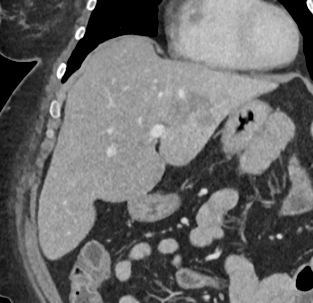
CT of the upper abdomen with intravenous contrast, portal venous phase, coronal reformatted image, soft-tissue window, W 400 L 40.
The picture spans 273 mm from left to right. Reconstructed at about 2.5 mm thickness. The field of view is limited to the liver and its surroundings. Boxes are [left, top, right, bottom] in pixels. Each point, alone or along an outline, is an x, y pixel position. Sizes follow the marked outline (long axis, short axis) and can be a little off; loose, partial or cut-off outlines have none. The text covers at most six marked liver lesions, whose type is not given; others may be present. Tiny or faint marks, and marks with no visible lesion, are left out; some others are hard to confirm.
Ovoid hypoattenuating mass in the left liver lobe, about 43 by 32 mm. It is hypoattenuating to the liver parenchyma by about 30 HU (70 versus 100 HU). Outline: 189,91 197,92 206,96 210,103 210,113 214,117 213,123 209,125 201,125 197,123 176,124 170,120 168,115 170,102 174,99 180,98 181,96.